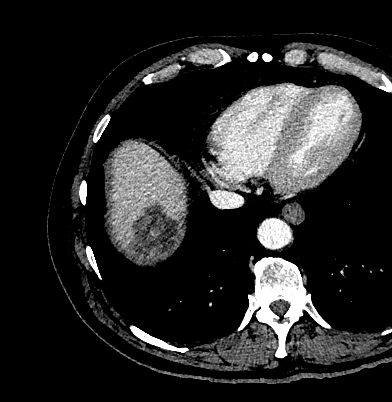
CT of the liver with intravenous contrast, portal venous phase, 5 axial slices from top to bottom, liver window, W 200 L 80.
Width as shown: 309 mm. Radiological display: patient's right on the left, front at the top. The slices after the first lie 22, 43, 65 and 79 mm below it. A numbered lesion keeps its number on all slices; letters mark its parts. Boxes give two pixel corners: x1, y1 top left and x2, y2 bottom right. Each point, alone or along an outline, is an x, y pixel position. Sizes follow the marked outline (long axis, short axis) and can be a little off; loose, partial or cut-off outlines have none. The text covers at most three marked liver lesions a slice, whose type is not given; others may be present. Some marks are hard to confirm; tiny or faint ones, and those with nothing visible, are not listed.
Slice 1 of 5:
(1) Hypoattenuating, poorly enhancing mass in the right lobe, about 46 by 38 mm. It is hypoattenuating to the liver parenchyma by about 60 HU (40 versus 100 HU). Its bounding box is x1=129 y1=204 x2=179 y2=259.
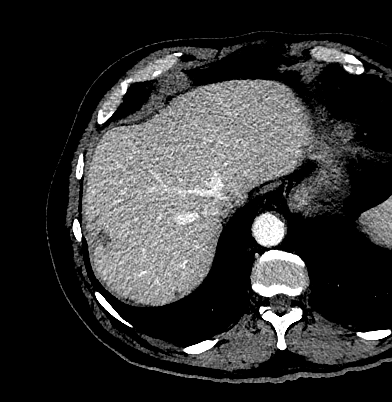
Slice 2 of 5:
(2) Hypoattenuating lesion in the right hepatic lobe. This slice passes near its upper end. It is hypoattenuating to the liver parenchyma by about 35 HU (65 versus 100 HU). Location on the image: (97, 238).
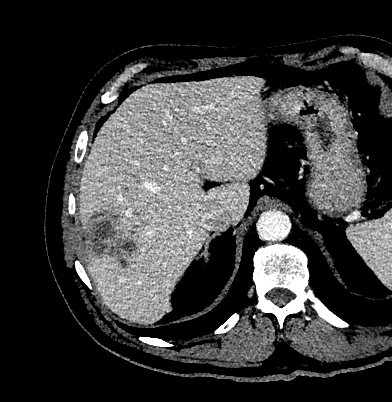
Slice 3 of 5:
(2) There is a hypoattenuating mass in the right liver lobe. Its attenuation is about 65 HU; the adjacent liver is about 105 HU. Location on the image: (102, 236).
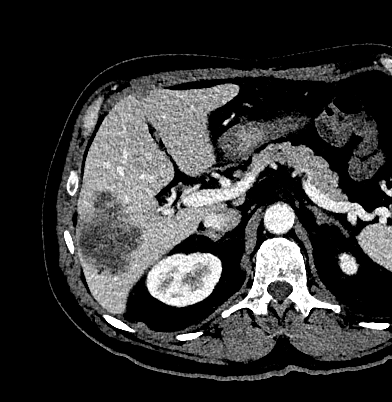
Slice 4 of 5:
(2) A poorly enhancing, hypoattenuating mass lesion is seen in the right liver lobe; it measures about 67 by 52 mm on this slice. Its attenuation is about 50 HU; the adjacent liver is about 115 HU. Location on the image: x1=77 y1=191 x2=141 y2=274.
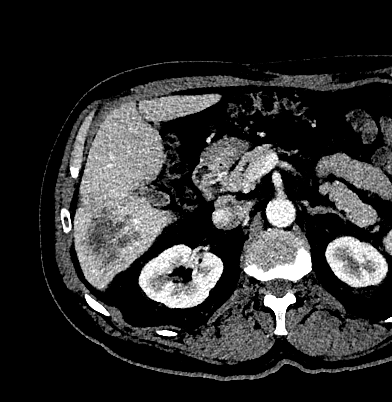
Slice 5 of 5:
(2) This slice shows a hypoattenuating mass lesion in the right hepatic lobe, about 45 by 41 mm. It is hypoattenuating to the liver parenchyma by about 55 HU (60 versus 115 HU). Location on the image: x1=86 y1=207 x2=138 y2=264.
Impression: Two marked liver lesions are seen on these slices in the right lobe.